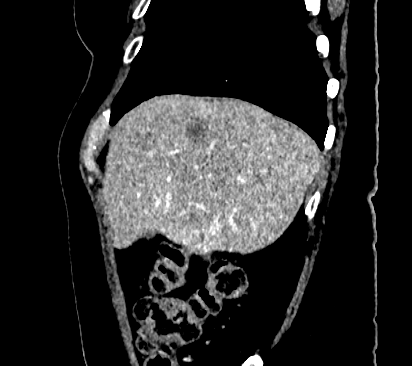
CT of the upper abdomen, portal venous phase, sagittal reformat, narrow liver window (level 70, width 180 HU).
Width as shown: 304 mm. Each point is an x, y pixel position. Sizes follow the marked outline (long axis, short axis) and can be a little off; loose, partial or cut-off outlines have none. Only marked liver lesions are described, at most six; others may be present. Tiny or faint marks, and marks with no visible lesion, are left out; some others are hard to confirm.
{"findings": "Two marked liver lesions are seen on this plane. (1) 18 x 17 mm rounded poorly enhancing, hypoattenuating lesion in the right hepatic lobe, at (196, 128). (2) Hypoattenuating lesion, 9 mm, in the right hepatic lobe, at (193, 217).", "appearance": "Lesion 1 measures about 55 HU against about 90 HU in the liver around it.", "impression": "Multiple liver lesions in the right lobe, up to 1.8 cm here."}